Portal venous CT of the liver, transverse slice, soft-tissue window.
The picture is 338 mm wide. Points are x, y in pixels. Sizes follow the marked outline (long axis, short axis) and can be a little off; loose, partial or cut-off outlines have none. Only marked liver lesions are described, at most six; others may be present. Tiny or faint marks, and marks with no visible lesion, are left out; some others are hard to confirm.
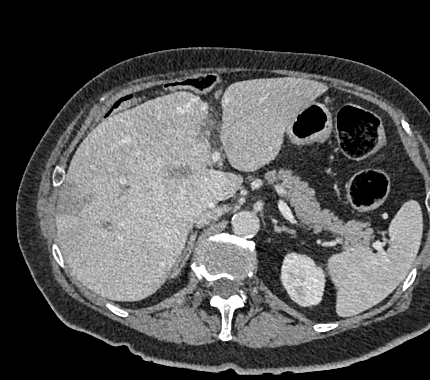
Two focal liver lesions are marked on this slice. (1) Rounded hypoattenuating mass, 3.2 x 2.8 cm, in the right liver lobe, at (71, 200). (2) Oval hypoattenuating lesion, in the liver, at (177, 173). This slice passes near its lower end. Lesion 1 is hypoattenuating to the liver parenchyma by about 40 HU (65 versus 105 HU).